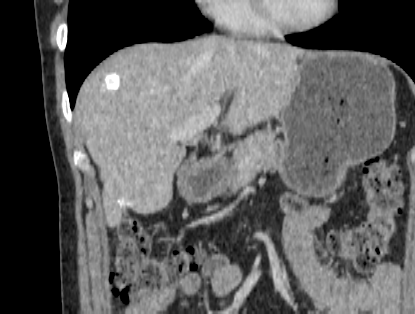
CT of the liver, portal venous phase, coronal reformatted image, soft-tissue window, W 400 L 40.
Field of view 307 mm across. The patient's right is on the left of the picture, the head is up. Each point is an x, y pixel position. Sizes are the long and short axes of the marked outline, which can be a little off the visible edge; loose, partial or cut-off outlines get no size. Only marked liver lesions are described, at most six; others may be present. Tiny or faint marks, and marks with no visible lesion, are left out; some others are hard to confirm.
There is a rounded markedly hyperattenuating lesion in the right lobe, measuring about 12 x 11 mm. It contains markedly hyperattenuating material (over 300 HU). It lies at (112, 82).